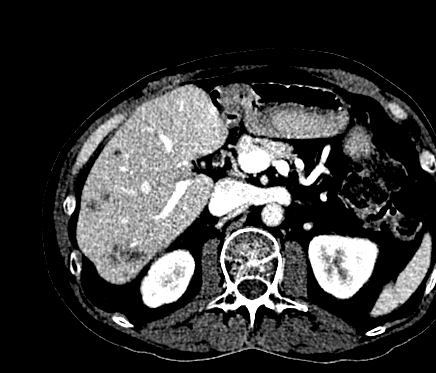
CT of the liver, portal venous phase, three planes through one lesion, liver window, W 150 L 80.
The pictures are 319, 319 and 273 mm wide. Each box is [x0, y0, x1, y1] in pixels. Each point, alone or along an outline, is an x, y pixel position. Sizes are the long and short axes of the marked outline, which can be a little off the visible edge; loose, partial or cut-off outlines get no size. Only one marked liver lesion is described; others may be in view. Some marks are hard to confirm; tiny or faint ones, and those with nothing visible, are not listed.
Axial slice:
Hypoattenuating lesion in the right liver lobe, about 25 x 11 mm. It is hypoattenuating to the liver parenchyma by about 40 HU (65 versus 105 HU). It lies within [110, 246, 143, 261].
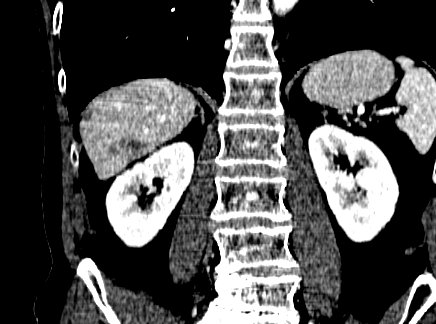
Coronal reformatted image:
26 x 12 mm overall. Its bounding box is [109, 138, 143, 153].
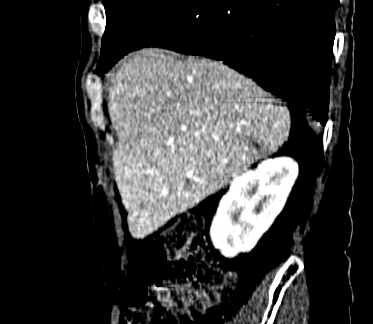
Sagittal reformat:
13 x 10 mm. Location on the image: [246, 138, 261, 151].
Impression: The lesion spans 26 mm transverse, 12 mm anteroposterior and 12 mm craniocaudal, volume about 1.7 mL.